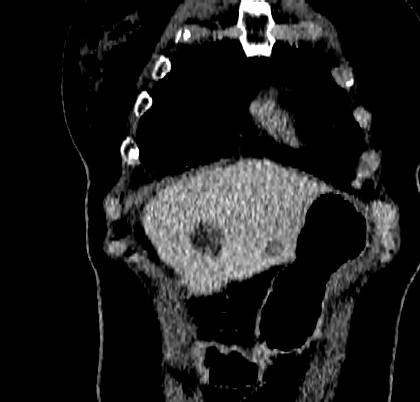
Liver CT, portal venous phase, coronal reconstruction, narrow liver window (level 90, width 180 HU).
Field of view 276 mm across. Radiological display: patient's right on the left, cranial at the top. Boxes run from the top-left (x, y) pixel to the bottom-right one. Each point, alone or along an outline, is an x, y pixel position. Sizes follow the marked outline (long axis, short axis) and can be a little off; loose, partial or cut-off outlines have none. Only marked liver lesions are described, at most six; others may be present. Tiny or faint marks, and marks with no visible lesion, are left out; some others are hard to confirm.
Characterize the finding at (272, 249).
Hypoattenuating focal lesion in the left lobe.
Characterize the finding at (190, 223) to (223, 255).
Poorly enhancing, hypoattenuating lesion in the left hepatic lobe, about 2.5 x 2.2 cm. Its attenuation is about 45 HU; the adjacent liver is about 110 HU. It is well circumscribed.